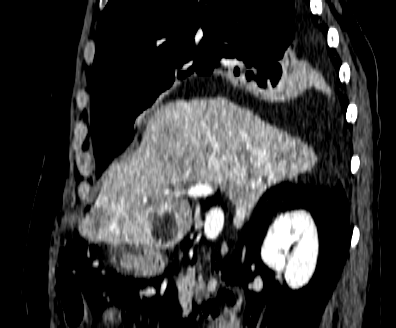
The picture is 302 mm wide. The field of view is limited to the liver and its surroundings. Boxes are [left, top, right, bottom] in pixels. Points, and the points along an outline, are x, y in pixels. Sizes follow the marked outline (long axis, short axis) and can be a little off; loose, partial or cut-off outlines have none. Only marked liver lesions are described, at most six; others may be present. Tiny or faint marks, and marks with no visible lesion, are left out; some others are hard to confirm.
CT of the liver with intravenous contrast, portal venous phase, sagittal reconstruction, liver window, W 200 L 100.
This plane shows at least three marked liver lesions. (1) Heterogeneously enhancing mass in the liver, at (176, 142). (2) 27 by 22 mm hypoattenuating, poorly enhancing lesion in the liver, within [149, 213, 177, 243]. (3) Oval hypoattenuating focal lesion, 22 by 17 mm, mainly in the left lobe, within [85, 207, 110, 233].